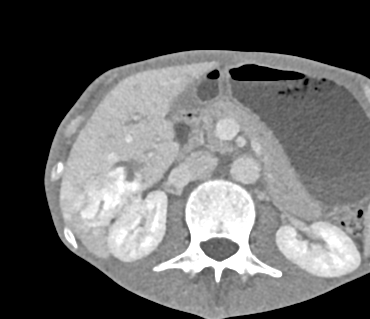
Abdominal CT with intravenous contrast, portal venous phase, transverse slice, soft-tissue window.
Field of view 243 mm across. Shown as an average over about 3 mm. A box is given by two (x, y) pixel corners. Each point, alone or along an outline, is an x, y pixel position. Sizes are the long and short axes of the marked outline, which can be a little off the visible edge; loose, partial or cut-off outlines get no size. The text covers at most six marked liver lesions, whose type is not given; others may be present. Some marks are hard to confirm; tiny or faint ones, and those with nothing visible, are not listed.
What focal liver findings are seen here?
There is an ovoid hyperattenuating mass in the right lobe, measuring about 48 by 28 mm.
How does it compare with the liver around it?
It measures about 180 HU against about 135 HU in the liver around it. Its attenuation is heterogeneous, from about 125 to 230 HU.
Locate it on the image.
Its bounding box is (78, 166)-(142, 227).